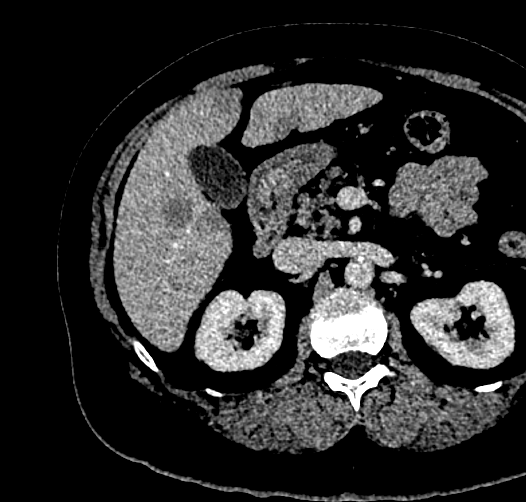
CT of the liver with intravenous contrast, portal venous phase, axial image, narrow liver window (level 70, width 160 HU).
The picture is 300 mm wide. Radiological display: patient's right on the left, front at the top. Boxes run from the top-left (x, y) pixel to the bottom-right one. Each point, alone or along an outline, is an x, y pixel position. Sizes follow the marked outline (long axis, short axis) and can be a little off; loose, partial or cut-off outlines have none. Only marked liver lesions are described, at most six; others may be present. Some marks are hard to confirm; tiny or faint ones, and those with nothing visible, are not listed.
On this image: There are at least three marked areas on this slice; they are parts of at least two liver lesions. (1a) Rounded hypoattenuating part, 22 x 22 mm, in the right hepatic lobe, within (159, 195) to (196, 230). (2) Hypoattenuating focal lesion, mainly in the left lobe, abutting the liver capsule, at (292, 118). (1b) Hypoattenuating part in the right lobe, subcapsular, at (211, 218). Part 1a measures about 55 HU against about 80 HU in the liver around it.
Impression: Multiple liver lesions in both lobes. All are hypoattenuating to the liver.